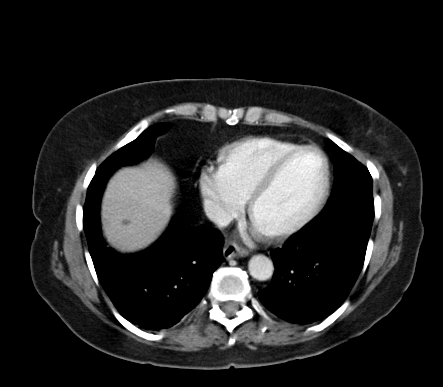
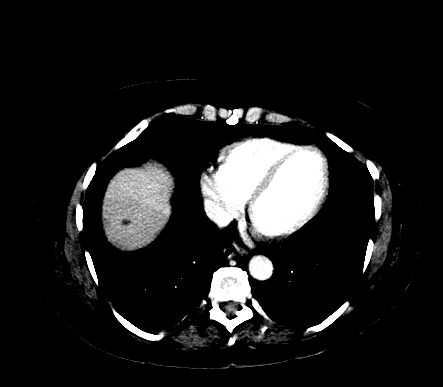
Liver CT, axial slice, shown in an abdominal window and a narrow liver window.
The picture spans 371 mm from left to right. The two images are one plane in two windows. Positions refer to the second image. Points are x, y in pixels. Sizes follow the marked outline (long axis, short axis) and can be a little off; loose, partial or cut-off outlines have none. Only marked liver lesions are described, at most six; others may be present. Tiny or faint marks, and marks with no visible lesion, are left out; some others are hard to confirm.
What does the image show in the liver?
There is a hypoattenuating focal lesion in the right lobe, measuring about 6 by 4 mm. It is too small to characterize.
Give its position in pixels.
It lies at (125, 222).